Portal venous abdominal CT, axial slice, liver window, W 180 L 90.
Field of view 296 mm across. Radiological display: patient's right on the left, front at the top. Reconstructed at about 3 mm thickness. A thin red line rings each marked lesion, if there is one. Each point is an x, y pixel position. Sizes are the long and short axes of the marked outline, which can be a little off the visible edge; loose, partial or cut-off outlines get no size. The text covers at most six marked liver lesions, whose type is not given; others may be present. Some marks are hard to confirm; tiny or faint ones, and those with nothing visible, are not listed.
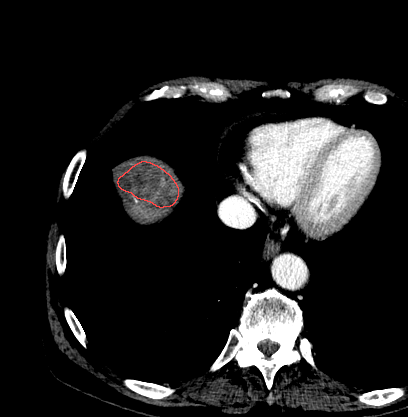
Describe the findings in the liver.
Ovoid lesion mainly in the right lobe, about 4.4 x 2.6 cm.